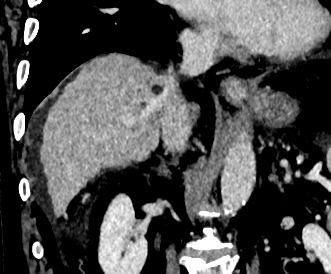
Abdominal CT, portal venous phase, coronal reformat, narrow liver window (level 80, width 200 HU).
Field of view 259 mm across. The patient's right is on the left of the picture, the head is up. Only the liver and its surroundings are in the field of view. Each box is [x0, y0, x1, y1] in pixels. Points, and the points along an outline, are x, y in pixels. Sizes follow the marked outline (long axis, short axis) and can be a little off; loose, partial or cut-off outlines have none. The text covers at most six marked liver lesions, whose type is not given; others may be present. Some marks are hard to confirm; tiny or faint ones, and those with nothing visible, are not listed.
Two marked liver lesions are seen on this plane. (1) 0.9 cm hypoattenuating focal lesion in the liver, outline 154,84 158,84 162,87 162,91 159,94 154,94 151,90. (2) Hypoattenuating lesion, 0.4 cm, in the right hepatic lobe, within [141, 102, 145, 105]. At this size, lesion 2 is too small to characterize.